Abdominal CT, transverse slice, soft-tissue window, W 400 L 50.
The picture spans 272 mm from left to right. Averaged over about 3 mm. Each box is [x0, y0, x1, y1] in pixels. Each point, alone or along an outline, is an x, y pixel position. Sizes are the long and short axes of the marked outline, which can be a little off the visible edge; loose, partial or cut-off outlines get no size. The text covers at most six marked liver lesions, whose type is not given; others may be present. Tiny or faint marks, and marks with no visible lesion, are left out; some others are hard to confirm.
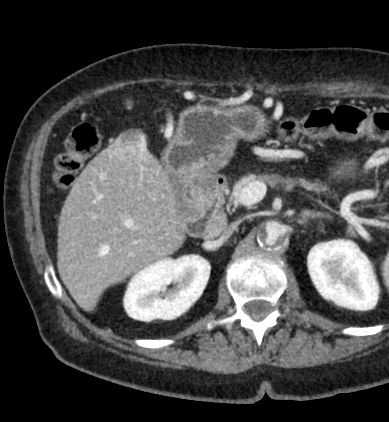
FINDINGS: Hypoattenuating focal lesion in the right hepatic lobe, anteriorly, abutting the liver capsule, about 12 x 8 mm. It is hypoattenuating to the liver parenchyma by about 35 HU (65 versus 100 HU). Outline: 129,131 136,132 138,139 135,141 122,141 122,136.
Conclusion: Hypoattenuating focal lesion, 1.2 cm, in the right hepatic lobe.